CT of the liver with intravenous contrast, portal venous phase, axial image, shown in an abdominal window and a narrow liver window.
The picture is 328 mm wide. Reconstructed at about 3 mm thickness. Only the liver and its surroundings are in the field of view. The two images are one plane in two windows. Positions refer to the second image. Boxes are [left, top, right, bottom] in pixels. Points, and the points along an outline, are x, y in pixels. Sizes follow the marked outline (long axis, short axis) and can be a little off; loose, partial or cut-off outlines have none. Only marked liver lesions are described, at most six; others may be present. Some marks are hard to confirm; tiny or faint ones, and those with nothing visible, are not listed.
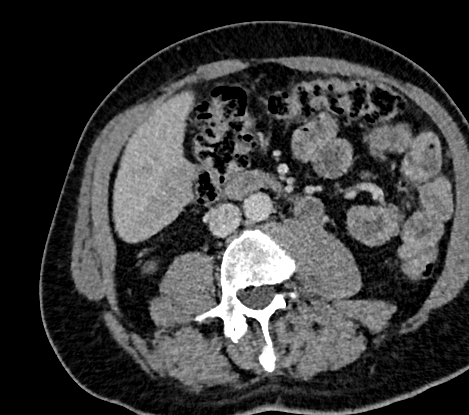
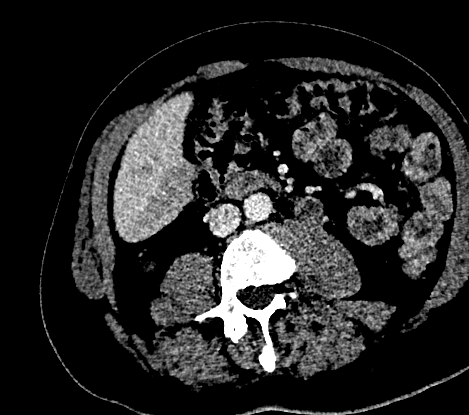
Two marked liver lesions are seen on this slice. (1) Slightly hypoattenuating lesion in the liver, at (173, 189). (2) Hypoattenuating lesion in the right lobe, at (146, 170). Lesion 1 is hypoattenuating to the liver parenchyma by about 15 HU (85 versus 100 HU). It could be a cluster of lesions or two adjacent lesions that have merged.